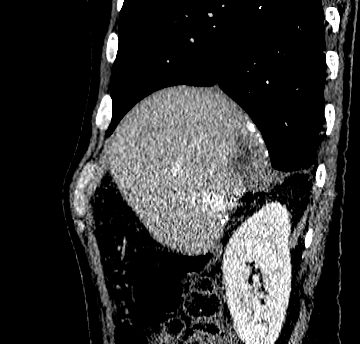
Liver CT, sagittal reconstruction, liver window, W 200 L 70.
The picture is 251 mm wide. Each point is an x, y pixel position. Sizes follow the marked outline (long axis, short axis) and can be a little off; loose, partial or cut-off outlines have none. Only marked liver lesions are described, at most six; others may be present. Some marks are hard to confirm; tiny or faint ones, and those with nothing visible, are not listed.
Description: This plane shows an ovoid hypoattenuating mass in the right lobe, toward the back, about 36 x 23 mm. It is hypoattenuating to the liver parenchyma by about 35 HU (50 versus 85 HU).
Impression: Ovoid hypoattenuating mass in the right lobe, up to 3.6 cm here.